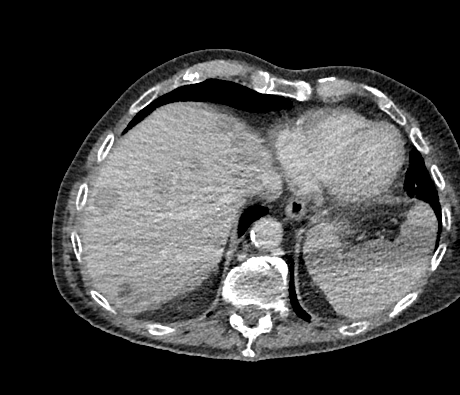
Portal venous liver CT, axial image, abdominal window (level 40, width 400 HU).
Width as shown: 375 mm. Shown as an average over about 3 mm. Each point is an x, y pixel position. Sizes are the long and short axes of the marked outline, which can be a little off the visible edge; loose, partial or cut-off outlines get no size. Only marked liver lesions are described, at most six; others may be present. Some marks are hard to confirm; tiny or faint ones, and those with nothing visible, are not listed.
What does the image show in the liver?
Four marked liver lesions are seen on this slice. (1) Lobulated hypoattenuating lesion in the left lobe, at (244, 146). (2) Round hypoattenuating lesion, 23 by 20 mm, in the right liver lobe, at (104, 200). (3) Oval hypoattenuating lesion, 18 by 14 mm, in the right hepatic lobe, at (162, 183). (4) Hypoattenuating lesion, 15 by 14 mm, in the right hepatic lobe, posteriorly, at (126, 290).
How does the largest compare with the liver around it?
Lesion 1 measures about 75 HU against about 100 HU in the liver around it. Its outline is notched, as when neighboring lesions touch.